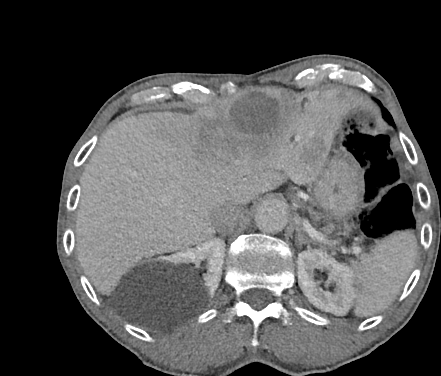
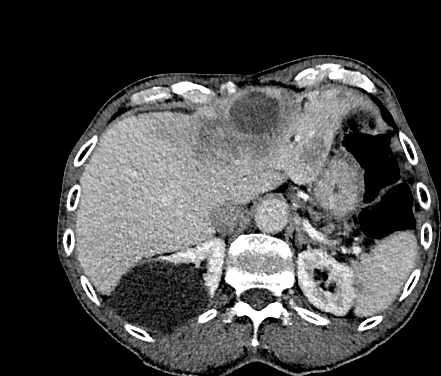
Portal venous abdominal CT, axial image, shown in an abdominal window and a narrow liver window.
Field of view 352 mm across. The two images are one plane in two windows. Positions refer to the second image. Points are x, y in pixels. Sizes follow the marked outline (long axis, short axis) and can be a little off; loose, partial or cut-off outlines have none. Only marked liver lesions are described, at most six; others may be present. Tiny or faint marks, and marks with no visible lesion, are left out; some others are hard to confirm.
{"findings": "Two marked liver lesions are seen on this slice. (1) 8.5 x 5.3 cm hypoattenuating lesion mainly in the left lobe, at (256, 121). (2) Hypoattenuating lesion, in the left lobe, at (312, 156).", "appearance": "Lesion 1 is hypoattenuating to the liver parenchyma by about 30 HU (60 versus 90 HU).", "impression": "Two liver lesions in the left lobe, the largest 8.5 cm on this slice."}